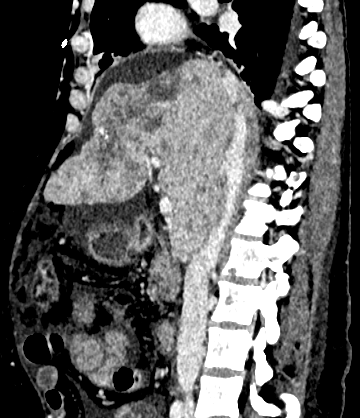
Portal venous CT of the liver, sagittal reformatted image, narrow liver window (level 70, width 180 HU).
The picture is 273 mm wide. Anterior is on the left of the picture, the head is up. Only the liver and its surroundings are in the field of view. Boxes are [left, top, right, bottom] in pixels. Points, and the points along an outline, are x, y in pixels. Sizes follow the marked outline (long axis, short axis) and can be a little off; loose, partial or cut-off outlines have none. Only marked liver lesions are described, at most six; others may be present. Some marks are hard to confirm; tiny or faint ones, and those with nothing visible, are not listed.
Description: There are at least five marked areas on this plane; they are parts of at least three liver lesions. (1a) Large lobulated hypoattenuating part mostly in the left hepatic lobe, at (129, 106). (1b) Faintly hypoattenuating part, in the left liver lobe, at (131, 176). (1c) Hypoattenuating part in the liver, at (162, 146). (2) Hypoattenuating lesion, 7 mm, in the left hepatic lobe, within [81, 193, 89, 201]. (3) Hypoattenuating lesion in the left lobe, at (68, 174). Lesion 2 is too small to characterize. Part 1a is hypoattenuating to the liver parenchyma by about 25 HU (70 versus 95 HU). It enhances unevenly, from about 40 to 95 HU. It could be a cluster of lesions or two adjacent lesions that have merged.
Impression: Multiple liver lesions. All are hypoattenuating to the liver.